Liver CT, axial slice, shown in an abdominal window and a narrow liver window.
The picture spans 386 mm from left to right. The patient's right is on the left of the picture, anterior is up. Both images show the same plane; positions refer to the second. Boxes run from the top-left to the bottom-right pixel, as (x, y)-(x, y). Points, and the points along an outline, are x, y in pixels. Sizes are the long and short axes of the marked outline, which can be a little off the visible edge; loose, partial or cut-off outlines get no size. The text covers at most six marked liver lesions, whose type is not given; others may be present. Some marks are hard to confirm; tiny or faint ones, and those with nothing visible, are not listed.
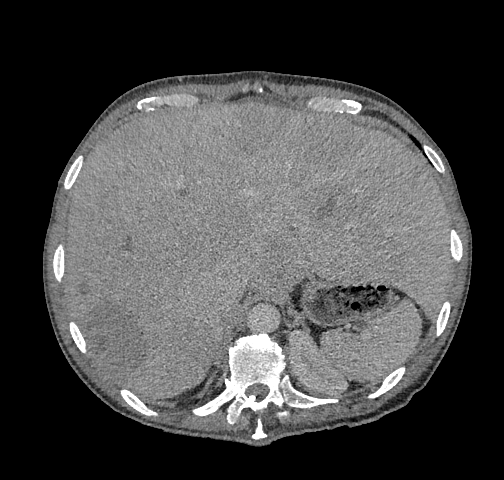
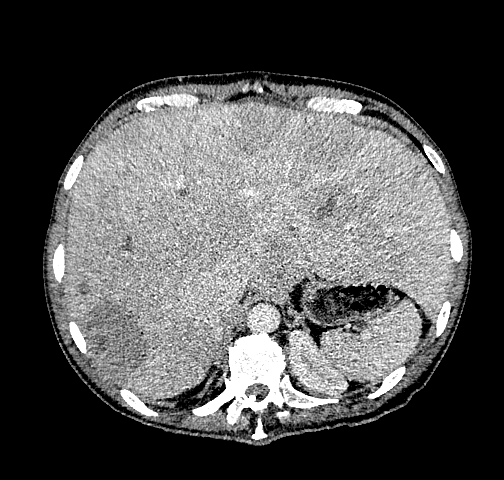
This slice shows at least six marked liver lesions. (1) Oval hypoattenuating mass lesion, 5.8 x 4.2 cm, in the right hepatic lobe, posteriorly, outline (106, 299) (127, 306) (132, 311) (138, 323) (143, 328) (148, 337) (149, 346) (145, 359) (138, 366) (121, 368) (110, 367) (101, 354) (97, 354) (94, 352) (89, 343) (89, 335) (83, 328) (82, 321) (87, 313) (94, 306). (2) Large hypoattenuating mass, in the left liver lobe, at (330, 206). (3) Slightly hypoattenuating mass in the liver, at (278, 250). (4) Slightly hypoattenuating mass lesion, in the left lobe, at (327, 154). (5) 1.2 x 1.1 cm round hypoattenuating lesion in the right lobe, outline (126, 236) (129, 236) (134, 244) (134, 247) (129, 251) (124, 250) (121, 247) (122, 240). (6) Hypoattenuating lesion, 0.9 cm, in the right liver lobe, outline (81, 283) (85, 283) (88, 286) (88, 291) (85, 294) (82, 294) (79, 291) (79, 285). At this size, lesion 6 is too small to characterize. Lesion 1's attenuation is about 40 HU; the adjacent liver is about 60 HU.